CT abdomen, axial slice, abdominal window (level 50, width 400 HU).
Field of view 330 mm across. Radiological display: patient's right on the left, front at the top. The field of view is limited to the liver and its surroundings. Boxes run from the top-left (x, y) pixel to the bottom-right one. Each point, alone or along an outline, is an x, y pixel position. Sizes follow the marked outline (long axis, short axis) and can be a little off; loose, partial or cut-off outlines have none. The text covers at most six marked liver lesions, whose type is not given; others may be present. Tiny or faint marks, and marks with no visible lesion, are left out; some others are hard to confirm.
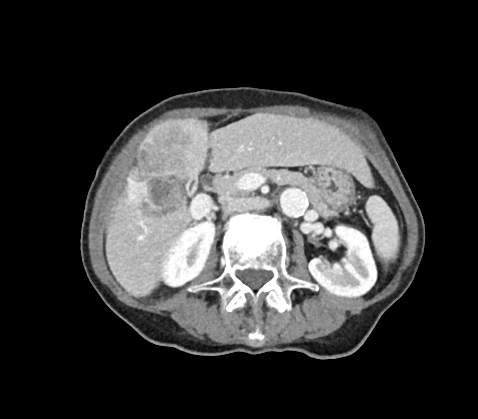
On this image: Hypoattenuating mass mainly in the right lobe, about 6.5 x 3.7 cm. It measures about 110 HU against about 150 HU in the liver around it. It is heterogeneous, ranging from about 55 to 140 HU. Its outline runs through 171,126 179,127 190,136 191,140 186,151 190,163 187,169 186,195 184,204 180,209 171,213 154,217 144,213 141,208 141,204 147,196 147,190 143,184 135,178 137,158 139,151 156,132.
Summary: Hypoattenuating mass mainly in the right lobe, up to 6.5 cm here.